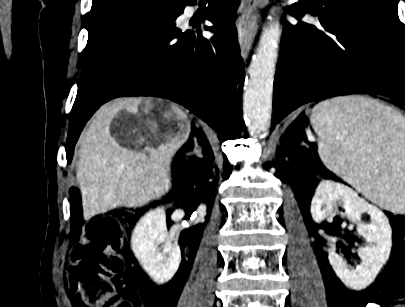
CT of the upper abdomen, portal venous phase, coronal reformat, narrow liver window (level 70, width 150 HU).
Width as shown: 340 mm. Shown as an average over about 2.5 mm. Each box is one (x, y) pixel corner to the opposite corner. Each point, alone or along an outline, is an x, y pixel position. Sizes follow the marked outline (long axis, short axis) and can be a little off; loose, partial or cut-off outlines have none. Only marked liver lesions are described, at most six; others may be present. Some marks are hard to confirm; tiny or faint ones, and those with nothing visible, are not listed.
{"findings": "An ovoid poorly enhancing, hypoattenuating lesion is seen in the right lobe, abutting the liver capsule; it measures about 6.6 x 4.3 cm on this plane.", "appearance": "It is hypoattenuating to the liver parenchyma by about 45 HU (45 versus 90 HU).", "position": "Its bounding box is (110, 98) to (187, 151).", "impression": "Ovoid poorly enhancing, hypoattenuating lesion in the right lobe, 6.6 cm on this plane."}